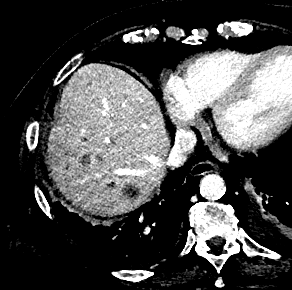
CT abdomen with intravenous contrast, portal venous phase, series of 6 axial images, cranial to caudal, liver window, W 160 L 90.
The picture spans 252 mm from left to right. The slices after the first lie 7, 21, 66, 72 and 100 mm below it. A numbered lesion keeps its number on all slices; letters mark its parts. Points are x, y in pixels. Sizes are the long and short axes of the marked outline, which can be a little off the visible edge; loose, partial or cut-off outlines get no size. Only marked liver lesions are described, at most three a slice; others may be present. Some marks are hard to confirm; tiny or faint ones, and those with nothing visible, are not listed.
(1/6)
Three focal liver lesions are marked on this slice. (1) 16 x 12 mm hypoattenuating, poorly enhancing focal lesion in the right lobe, at (129, 191). (2) Hypoattenuating lesion, 10 x 8 mm, in the right lobe, at (85, 160). (3) Hypoattenuating focal lesion, 6 mm, in the right hepatic lobe, at (111, 185). At this size, lesion 3 is too small to characterize. Lesion 1 is hypoattenuating to the liver parenchyma by about 65 HU (45 versus 110 HU).
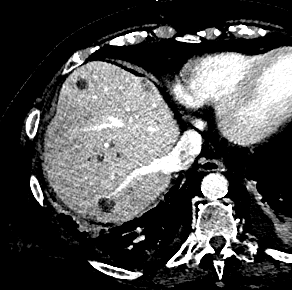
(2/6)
Four focal liver lesions are marked on this slice. (4) 15 x 13 mm round hypoattenuating focal lesion in the right hepatic lobe, toward the back, at (105, 205). (5) Rounded hypoattenuating focal lesion, 11 x 10 mm, in the right liver lobe, anteriorly, at (81, 84). (6) 10 x 7 mm hypoattenuating lesion in the liver, at (146, 87). Lesion 4 measures about 40 HU against about 105 HU in the liver around it. Its margin is well defined.
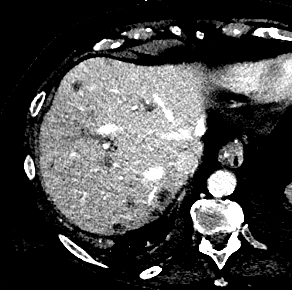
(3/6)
This slice shows at least six marked liver lesions. (7) 15 x 14 mm round poorly enhancing, hypoattenuating focal lesion in the right lobe, posteriorly, at (164, 197). (8) 10 x 8 mm hypoattenuating lesion in the right liver lobe, toward the back, at (118, 227). (9) Hypoattenuating lesion, in the right liver lobe, posteriorly, at (130, 204). Lesion 7 measures about 45 HU against about 110 HU in the liver around it.
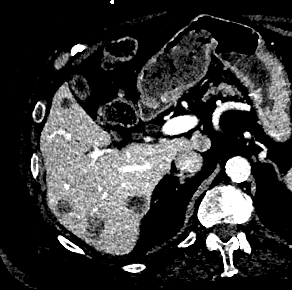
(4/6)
Four focal liver lesions are marked on this slice. (10) 20 x 17 mm hypoattenuating focal lesion in the right liver lobe, posteriorly, at (94, 228). (11) Round hypoattenuating, poorly enhancing focal lesion, 18 x 15 mm, in the right liver lobe, toward the back, at (137, 204). (12) 14 x 12 mm rounded hypoattenuating lesion in the right hepatic lobe, toward the back, at (63, 207). Lesion 10 measures about 65 HU against about 110 HU in the liver around it.
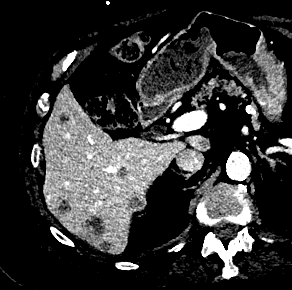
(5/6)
Six marked liver lesions are seen on this slice. (10) Hypoattenuating, poorly enhancing lesion in the right lobe, posteriorly, at (94, 227). (12) 11 x 11 mm round hypoattenuating, poorly enhancing lesion in the right liver lobe, posteriorly, at (63, 206). (11) 12 x 10 mm round hypoattenuating lesion in the right liver lobe, posteriorly, at (136, 202). Lesion 10's attenuation is about 60 HU; the adjacent liver is about 110 HU.
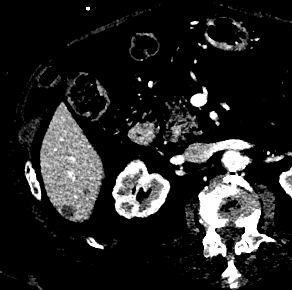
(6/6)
Two marked liver lesions are seen on this slice. (13) Poorly enhancing, hypoattenuating lesion, 13 x 11 mm, in the right lobe, posteriorly, abutting the liver capsule, at (68, 212). (14) Hypoattenuating lesion, 5 mm, in the right liver lobe, at (86, 191). Lesion 14 is too small to characterize. Lesion 13's attenuation is about 45 HU; the adjacent liver is about 105 HU. Its margin is well defined.
Conclusion: The scan holds more than 15 marked liver lesions.